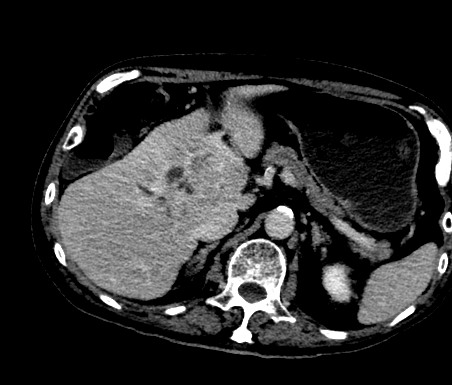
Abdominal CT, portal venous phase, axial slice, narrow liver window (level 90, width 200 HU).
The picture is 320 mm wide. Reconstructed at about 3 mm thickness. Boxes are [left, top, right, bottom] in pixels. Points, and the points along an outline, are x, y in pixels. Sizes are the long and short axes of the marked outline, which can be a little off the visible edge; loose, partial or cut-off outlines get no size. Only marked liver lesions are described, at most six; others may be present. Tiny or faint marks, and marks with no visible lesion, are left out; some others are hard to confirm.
On this image: There is a heterogeneously enhancing lesion in the liver. This slice passes near its lower end. It ranges from about 45 to 125 HU. Location on the image: (196, 173).
Summary: Heterogeneously enhancing lesion in the liver.